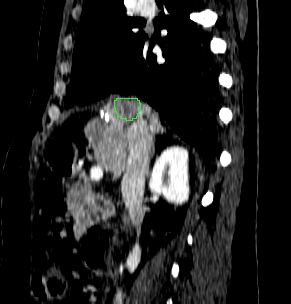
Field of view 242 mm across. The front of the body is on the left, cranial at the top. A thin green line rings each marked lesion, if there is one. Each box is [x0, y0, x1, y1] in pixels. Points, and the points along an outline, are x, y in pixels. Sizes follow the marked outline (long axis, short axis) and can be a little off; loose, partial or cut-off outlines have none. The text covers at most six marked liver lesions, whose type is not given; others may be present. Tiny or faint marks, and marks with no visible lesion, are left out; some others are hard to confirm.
Abdominal CT, sagittal reformat, liver window.
{"findings": "Rounded hypoattenuating focal lesion in the liver, about 2.1 x 2.0 cm.", "appearance": "It measures about 90 HU against about 115 HU in the liver around it.", "impression": "Rounded hypoattenuating focal lesion in the liver, 2.1 cm on this plane."}